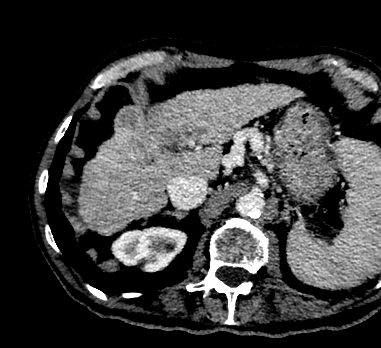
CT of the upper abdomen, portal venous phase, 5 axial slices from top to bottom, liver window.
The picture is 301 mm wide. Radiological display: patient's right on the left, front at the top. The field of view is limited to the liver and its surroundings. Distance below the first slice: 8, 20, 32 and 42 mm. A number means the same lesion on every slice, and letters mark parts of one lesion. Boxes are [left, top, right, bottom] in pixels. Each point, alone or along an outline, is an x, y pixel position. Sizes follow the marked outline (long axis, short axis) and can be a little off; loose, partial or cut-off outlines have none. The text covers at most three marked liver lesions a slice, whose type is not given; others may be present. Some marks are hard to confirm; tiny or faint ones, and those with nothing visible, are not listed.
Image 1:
This slice shows two marked liver lesions. (1) Hypoattenuating focal lesion in the liver, at (171, 140). This slice passes near its upper end. (2) 1.7 x 1.5 cm mildly hypoattenuating lesion in the right hepatic lobe, abutting the liver capsule, within [118, 109, 138, 126]. Lesion 1's attenuation is about 70 HU; the adjacent liver is about 95 HU.
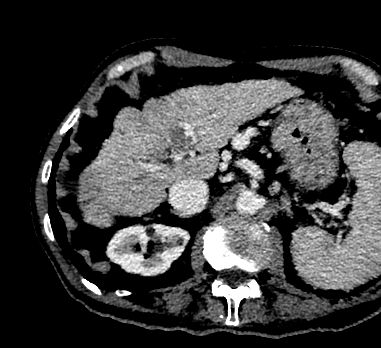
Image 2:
This slice shows two marked liver lesions. (1) Hypoattenuating lesion in the liver, at (174, 139). (3) Hypoattenuating lesion in the right liver lobe, at (86, 202). Lesion 1 measures about 75 HU against about 95 HU in the liver around it.
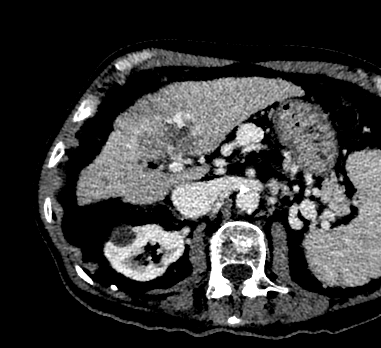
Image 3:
(1) A hypoattenuating lesion is seen in the liver; it measures about 4.5 x 3.0 cm on this slice. Its attenuation is about 75 HU; the adjacent liver is about 95 HU. Position: [138, 123, 193, 160].
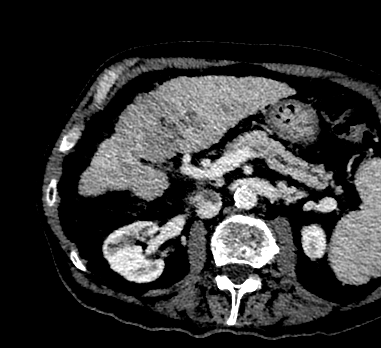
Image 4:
Two marked liver lesions are seen on this slice. (1) 3.2 x 2.8 cm round mildly hypoattenuating mass in the liver, within [143, 122, 178, 160]. (4) Hypoattenuating focal lesion, in the liver, at (189, 120). Lesion 1 measures about 80 HU against about 95 HU in the liver around it.
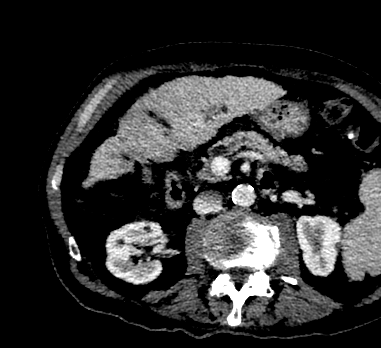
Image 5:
(5) A hypoattenuating focal lesion is seen in the left liver lobe. It is hypoattenuating to the liver parenchyma by about 35 HU (65 versus 100 HU). Position: (215, 111).
Conclusion: Five liver lesions are marked in the scan in both lobes.